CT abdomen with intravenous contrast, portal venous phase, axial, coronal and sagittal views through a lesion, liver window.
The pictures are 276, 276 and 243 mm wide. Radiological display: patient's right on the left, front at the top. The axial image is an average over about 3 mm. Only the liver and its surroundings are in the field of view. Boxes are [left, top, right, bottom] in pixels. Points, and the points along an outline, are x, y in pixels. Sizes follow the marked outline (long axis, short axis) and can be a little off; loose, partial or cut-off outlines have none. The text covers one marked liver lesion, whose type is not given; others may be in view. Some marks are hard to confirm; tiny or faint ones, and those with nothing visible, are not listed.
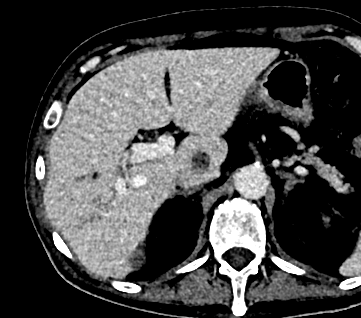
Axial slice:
This slice shows a round hypoattenuating, poorly enhancing lesion in the liver, about 17 x 15 mm. Its attenuation is about 45 HU; the adjacent liver is about 100 HU. Its bounding box is [191, 151, 210, 172].
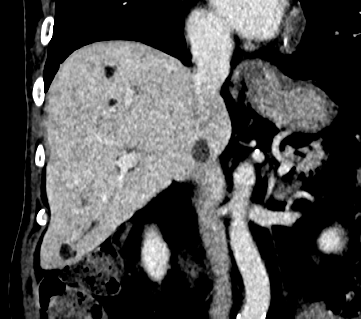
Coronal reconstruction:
19 x 16 mm. It lies within [191, 138, 210, 162].
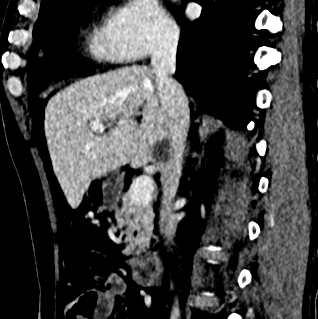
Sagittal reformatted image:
21 x 18 mm. It lies within [151, 138, 172, 162].
IMPRESSION: The lesion is 1.5 x 1.7 x 1.9 cm in extent (transverse x anteroposterior x craniocaudal), about 2.7 mL.